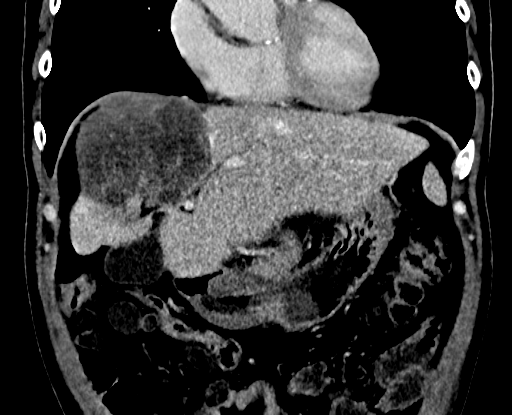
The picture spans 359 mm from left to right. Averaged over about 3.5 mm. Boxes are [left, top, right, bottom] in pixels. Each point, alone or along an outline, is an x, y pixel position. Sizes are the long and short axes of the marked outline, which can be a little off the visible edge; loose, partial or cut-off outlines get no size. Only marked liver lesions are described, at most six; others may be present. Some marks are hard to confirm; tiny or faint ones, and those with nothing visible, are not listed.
Liver CT, portal venous phase, coronal reformatted image, narrow liver window (level 80, width 150 HU).
On this image: There is a large hypoattenuating, poorly enhancing mass lesion mostly in the right hepatic lobe, subcapsular. It is hypoattenuating to the liver parenchyma by about 45 HU (45 versus 90 HU). Location on the image: (154, 147).
Summary: Large hypoattenuating, poorly enhancing mass lesion mostly in the right hepatic lobe on this plane.